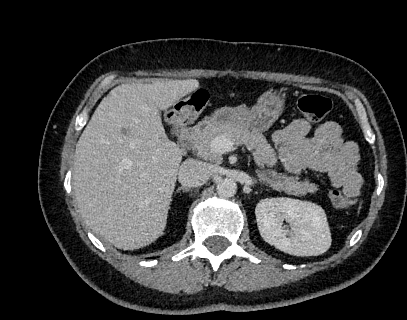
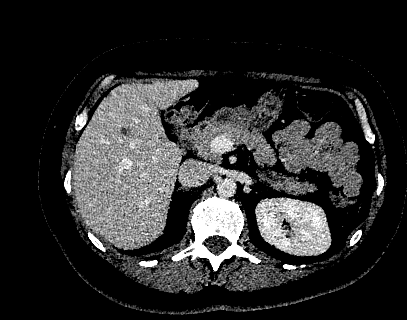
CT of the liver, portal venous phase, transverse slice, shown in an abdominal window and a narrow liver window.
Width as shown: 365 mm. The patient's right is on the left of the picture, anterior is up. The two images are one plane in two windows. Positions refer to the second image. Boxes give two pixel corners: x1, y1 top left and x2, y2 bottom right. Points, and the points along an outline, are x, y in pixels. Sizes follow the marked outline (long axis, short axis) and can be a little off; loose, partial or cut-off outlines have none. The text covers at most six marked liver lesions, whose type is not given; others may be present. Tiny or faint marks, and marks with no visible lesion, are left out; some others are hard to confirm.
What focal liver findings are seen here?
Hypoattenuating lesion in the right hepatic lobe, about 9 mm. It is too small to characterize.
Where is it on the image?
Position: x1=120 y1=127 x2=129 y2=135.